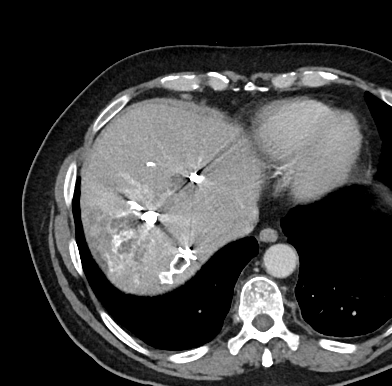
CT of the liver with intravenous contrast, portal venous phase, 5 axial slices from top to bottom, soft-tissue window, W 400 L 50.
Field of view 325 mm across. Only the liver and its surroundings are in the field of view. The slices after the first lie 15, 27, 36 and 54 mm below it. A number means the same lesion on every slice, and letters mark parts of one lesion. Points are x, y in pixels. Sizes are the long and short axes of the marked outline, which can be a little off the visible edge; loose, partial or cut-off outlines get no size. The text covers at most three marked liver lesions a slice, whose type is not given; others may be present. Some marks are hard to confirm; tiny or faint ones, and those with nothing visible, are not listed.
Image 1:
This slice shows two marked liver lesions. (1) Large heterogeneous lesion, in the right lobe, at (143, 248). (2) 13 by 10 mm hypoattenuating, poorly enhancing focal lesion in the liver, at (178, 181). Lesion 1 contains markedly hyperattenuating material (over 1000 HU).
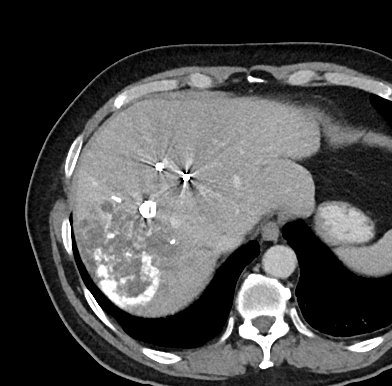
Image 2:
(1) Large heterogeneous mass in the right lobe. Its attenuation is heterogeneous, from about 35 to 245 HU. A markedly hyperattenuating focus of over 300 HU lies within it. Position: (138, 269).
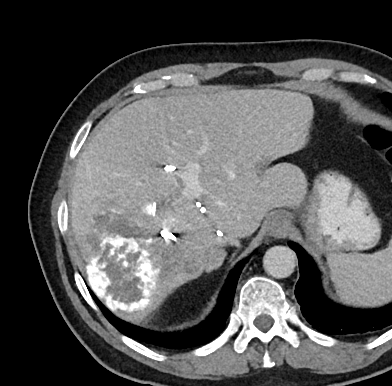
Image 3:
(1) Large heterogeneous mass lesion in the right liver lobe. Location on the image: (125, 261).
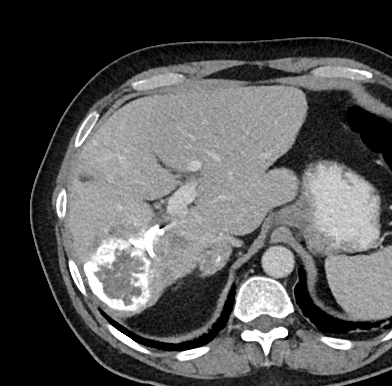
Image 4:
(1) Heterogeneous lesion in the right liver lobe, about 89 by 73 mm. A markedly hyperattenuating focus of over 300 HU lies within it.
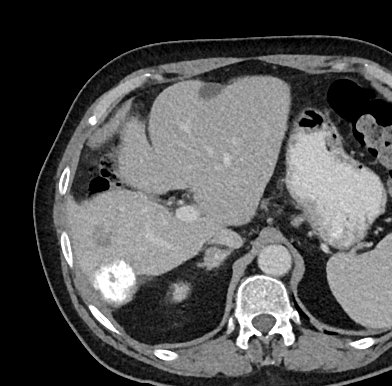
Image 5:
This slice shows three marked liver lesions. (1) Heterogeneous lesion in the right liver lobe, posteriorly, abutting the liver capsule, at (117, 281). It is larger on the slices above. (3) Oval hypoattenuating focal lesion, 20 by 14 mm, in the left liver lobe, subcapsular, at (209, 90). (4) 19 by 13 mm hypoattenuating lesion in the right liver lobe, at (102, 238). A markedly hyperattenuating focus of over 300 HU lies within lesion 1.
Impression: These slices show four marked liver lesions in both lobes.